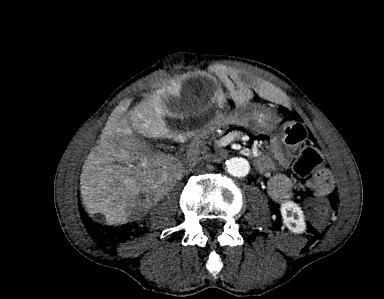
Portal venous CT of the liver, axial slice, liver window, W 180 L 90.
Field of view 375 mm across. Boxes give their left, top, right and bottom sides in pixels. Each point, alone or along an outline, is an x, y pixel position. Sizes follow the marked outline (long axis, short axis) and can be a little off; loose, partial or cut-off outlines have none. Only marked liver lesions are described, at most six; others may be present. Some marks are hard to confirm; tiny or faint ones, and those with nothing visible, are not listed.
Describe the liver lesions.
Four marked liver lesions are seen on this slice. (1) Large hypoattenuating lesion, mostly in the left hepatic lobe, at (190, 102). This slice passes near its lower end. (2) Hypoattenuating lesion, in the right hepatic lobe, at (139, 205). (3) 13 by 11 mm round hypoattenuating lesion in the right hepatic lobe, outline (95, 213) (101, 213) (104, 216) (104, 221) (101, 223) (95, 222) (93, 219) (93, 215). (4) Slightly hypoattenuating lesion, in the left hepatic lobe, at (247, 80). It is larger on the slices above.
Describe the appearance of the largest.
Lesion 1 measures about 50 HU against about 80 HU in the liver around it. It enhances only in part, measuring from about 35 to 100 HU.